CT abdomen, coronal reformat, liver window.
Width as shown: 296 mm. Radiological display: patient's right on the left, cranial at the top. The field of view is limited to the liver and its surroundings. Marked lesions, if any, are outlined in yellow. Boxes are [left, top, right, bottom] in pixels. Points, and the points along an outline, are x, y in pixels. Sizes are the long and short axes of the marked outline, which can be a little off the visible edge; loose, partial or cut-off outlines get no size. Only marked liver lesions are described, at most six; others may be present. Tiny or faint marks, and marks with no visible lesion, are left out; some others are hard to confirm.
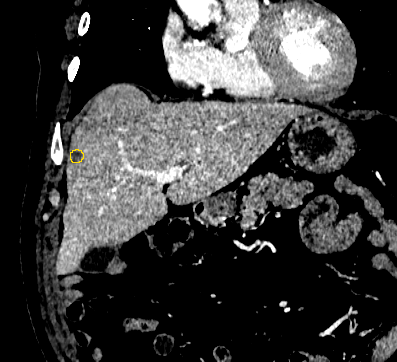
Description: A hypoattenuating lesion is seen in the right hepatic lobe; it measures about 0.9 cm on this plane. At this size it is too small to characterize.
Conclusion: Hypoattenuating lesion in the right hepatic lobe, up to 9 mm here.